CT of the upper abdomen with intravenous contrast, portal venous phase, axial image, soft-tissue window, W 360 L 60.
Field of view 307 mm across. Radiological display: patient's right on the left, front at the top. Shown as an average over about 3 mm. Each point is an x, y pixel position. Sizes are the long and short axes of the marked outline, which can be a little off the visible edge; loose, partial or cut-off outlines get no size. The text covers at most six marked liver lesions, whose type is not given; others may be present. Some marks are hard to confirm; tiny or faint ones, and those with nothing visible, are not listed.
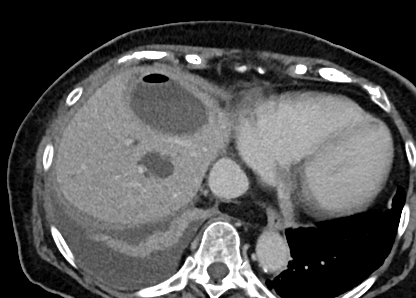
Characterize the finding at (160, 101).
Ovoid hypoattenuating lesion in the liver, about 62 x 38 mm. It measures about 15 HU against about 80 HU in the liver around it. It is heterogeneous, ranging from about -35 to 30 HU. It is well defined.
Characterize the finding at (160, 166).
Oval hypoattenuating lesion in the liver, about 24 x 17 mm. It is hypoattenuating to the liver parenchyma by about 75 HU (10 versus 85 HU). It is well defined.